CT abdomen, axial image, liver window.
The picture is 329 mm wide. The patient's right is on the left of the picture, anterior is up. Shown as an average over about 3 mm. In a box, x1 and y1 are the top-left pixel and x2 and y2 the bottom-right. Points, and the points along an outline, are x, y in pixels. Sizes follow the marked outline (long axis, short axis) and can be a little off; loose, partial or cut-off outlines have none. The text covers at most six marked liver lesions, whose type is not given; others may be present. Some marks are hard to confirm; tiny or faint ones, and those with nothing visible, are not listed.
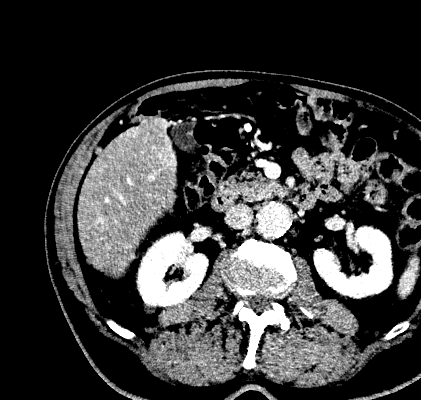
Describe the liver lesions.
This slice shows a hyperattenuating focal lesion in the liver, abutting the liver capsule.
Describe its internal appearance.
It measures about 95 HU against about 75 HU in the liver around it.
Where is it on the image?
Location on the image: (166, 155).